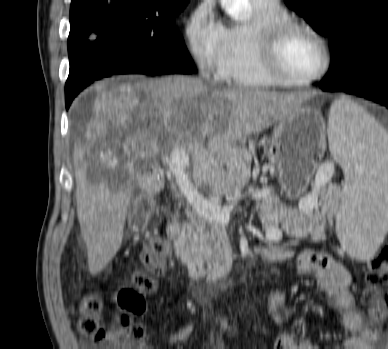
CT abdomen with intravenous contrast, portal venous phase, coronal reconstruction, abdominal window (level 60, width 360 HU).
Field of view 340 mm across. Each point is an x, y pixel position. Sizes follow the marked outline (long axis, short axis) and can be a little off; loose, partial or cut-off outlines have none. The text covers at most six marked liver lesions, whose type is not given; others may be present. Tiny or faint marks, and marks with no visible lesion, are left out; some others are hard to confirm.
Large lobulated hypoattenuating lesion mainly in the right lobe. It measures about 50 HU against about 80 HU in the liver around it. It is partially enhancing, ranging from about 25 to 85 HU. It could be a cluster of lesions or two adjacent lesions that have merged. Location on the image: (128, 133).